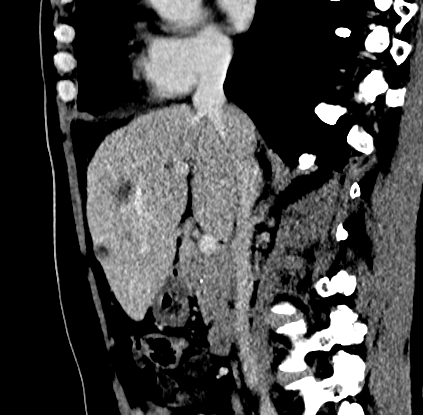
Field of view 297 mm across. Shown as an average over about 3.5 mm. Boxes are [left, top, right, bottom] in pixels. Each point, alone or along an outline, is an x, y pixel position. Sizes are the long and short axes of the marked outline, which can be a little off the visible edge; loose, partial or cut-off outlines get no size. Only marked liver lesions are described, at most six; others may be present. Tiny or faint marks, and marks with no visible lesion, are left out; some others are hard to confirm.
Liver CT with intravenous contrast, portal venous phase, sagittal reformatted image, narrow liver window (level 80, width 150 HU).
On this image: This plane shows two marked liver lesions. (1) Poorly enhancing, hypoattenuating focal lesion in the left lobe, at (121, 192). This plane passes near its edge. (2) 10 by 9 mm rounded hypoattenuating, poorly enhancing lesion in the left liver lobe, subcapsular, within [96, 245, 108, 257]. Lesion 1 measures about 55 HU against about 100 HU in the liver around it.
IMPRESSION: Two liver lesions in the left lobe on this plane.